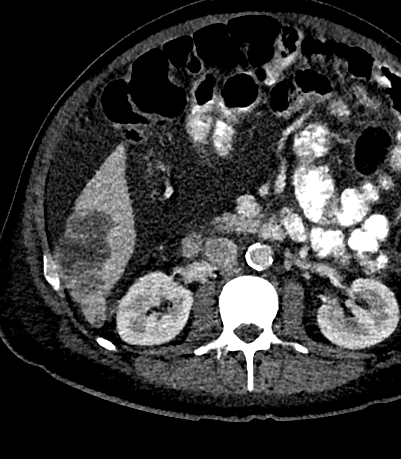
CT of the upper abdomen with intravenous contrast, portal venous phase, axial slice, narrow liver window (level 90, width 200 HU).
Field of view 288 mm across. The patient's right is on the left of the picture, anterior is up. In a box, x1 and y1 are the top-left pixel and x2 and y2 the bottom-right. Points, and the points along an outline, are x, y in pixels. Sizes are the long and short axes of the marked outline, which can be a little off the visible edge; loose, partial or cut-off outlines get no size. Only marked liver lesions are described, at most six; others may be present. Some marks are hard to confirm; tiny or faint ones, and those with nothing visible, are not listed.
This slice shows a hypoattenuating, poorly enhancing lesion in the right liver lobe, about 60 x 41 mm. It measures about 55 HU against about 105 HU in the liver around it. Its bounding box is x1=55 y1=211 x2=113 y2=293.